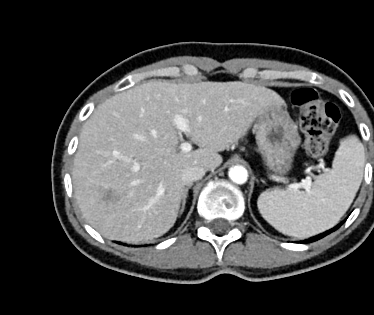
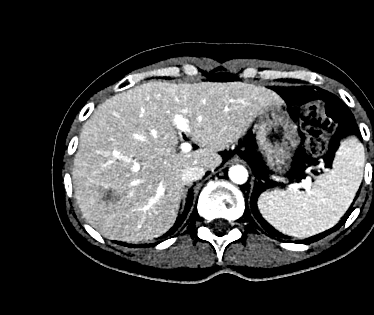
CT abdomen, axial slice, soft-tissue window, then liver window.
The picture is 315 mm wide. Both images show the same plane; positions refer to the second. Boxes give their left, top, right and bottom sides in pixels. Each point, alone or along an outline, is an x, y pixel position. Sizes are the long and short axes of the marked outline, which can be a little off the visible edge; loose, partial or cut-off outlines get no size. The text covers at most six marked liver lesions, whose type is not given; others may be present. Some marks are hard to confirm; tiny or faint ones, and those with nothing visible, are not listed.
- Findings: There is an oval hypoattenuating lesion in the right liver lobe, posteriorly, measuring about 1.8 x 1.3 cm.
- Appearance: Its attenuation is about 85 HU; the adjacent liver is about 120 HU.
- Position: Its bounding box is left=99, top=188, right=118, bottom=203.
- Impression: Oval hypoattenuating lesion in the right liver lobe, up to 1.8 cm here.